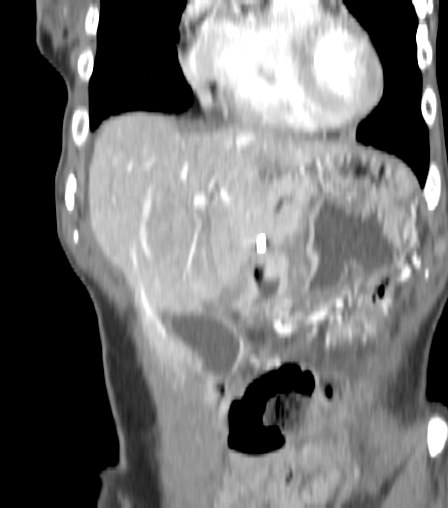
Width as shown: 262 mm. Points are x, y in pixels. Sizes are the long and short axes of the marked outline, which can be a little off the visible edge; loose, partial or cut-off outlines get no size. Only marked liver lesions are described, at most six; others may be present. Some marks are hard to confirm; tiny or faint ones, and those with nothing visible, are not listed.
CT of the liver, coronal reformat, soft-tissue window, W 400 L 40.
- Findings: This plane shows a hypoattenuating focal lesion in the left liver lobe.
- Appearance: It measures about 85 HU against about 140 HU in the liver around it.
- Position: (272, 168).
- Impression: Hypoattenuating focal lesion in the left liver lobe.